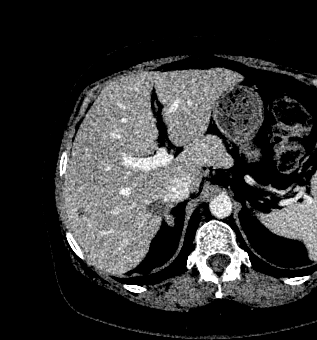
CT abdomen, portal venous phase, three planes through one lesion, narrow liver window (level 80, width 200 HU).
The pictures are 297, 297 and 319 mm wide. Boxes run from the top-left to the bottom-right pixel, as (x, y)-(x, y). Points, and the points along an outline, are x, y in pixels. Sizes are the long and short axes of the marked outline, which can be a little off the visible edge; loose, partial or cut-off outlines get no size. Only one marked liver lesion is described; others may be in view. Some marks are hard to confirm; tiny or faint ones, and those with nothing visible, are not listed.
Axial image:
There is a poorly enhancing, hypoattenuating lesion in the right hepatic lobe, measuring about 17 x 14 mm. Its attenuation is about 50 HU; the adjacent liver is about 95 HU. Its bounding box is (147, 200)-(164, 214).
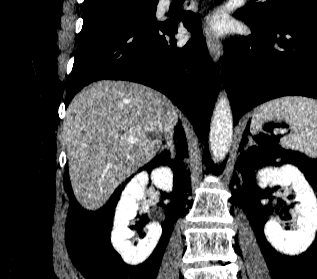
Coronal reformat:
17 x 12 mm. Location on the image: (147, 129)-(164, 140).
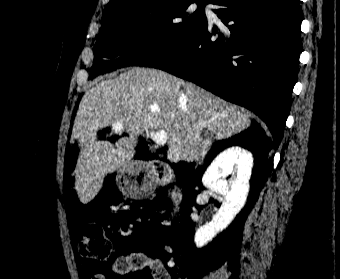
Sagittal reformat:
15 x 11 mm. Position: (200, 128)-(214, 141).
Summary: The lesion spans 18 mm transverse, 14 mm anteroposterior and 13 mm craniocaudal, volume about 1.5 mL.